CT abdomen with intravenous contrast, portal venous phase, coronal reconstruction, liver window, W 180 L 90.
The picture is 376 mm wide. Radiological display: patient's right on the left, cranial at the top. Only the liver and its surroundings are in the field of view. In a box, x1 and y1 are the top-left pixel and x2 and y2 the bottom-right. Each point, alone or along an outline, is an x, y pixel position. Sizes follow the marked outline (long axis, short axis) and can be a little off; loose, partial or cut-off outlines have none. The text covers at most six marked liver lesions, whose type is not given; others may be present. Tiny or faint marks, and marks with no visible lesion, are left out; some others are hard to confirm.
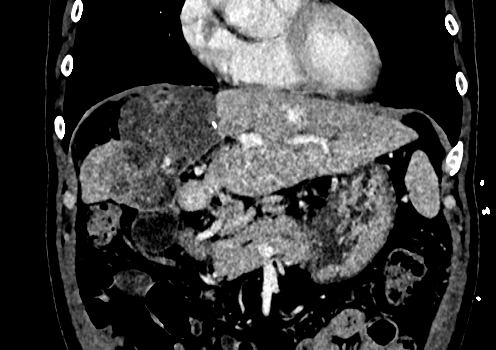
There is a large lobulated hypoattenuating lesion mainly in the right lobe. Its attenuation is about 55 HU; the adjacent liver is about 105 HU. It is partially enhancing, ranging from about 30 to 85 HU. It could be a cluster of lesions or two adjacent lesions that have merged. Position: (172, 127).